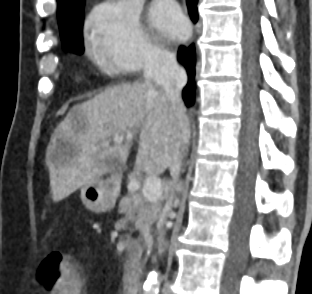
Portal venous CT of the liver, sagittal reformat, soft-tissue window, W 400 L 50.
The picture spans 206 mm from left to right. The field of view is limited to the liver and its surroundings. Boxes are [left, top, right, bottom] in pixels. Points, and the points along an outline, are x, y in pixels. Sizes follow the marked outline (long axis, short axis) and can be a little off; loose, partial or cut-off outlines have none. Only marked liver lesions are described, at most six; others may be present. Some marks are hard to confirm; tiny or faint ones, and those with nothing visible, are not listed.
On this image: Two marked liver lesions are seen on this plane. (1) Hypoattenuating mass lesion, 44 x 21 mm, in the left lobe, within [47, 108, 89, 169]. (2) Hypoattenuating, poorly enhancing lesion in the liver, at (112, 162). This plane passes near its edge. Lesion 1 is hypoattenuating to the liver parenchyma by about 50 HU (50 versus 100 HU). It is partially enhancing, ranging from about 25 to 75 HU.
Conclusion: Two liver lesions, the largest 4.4 cm on this plane.